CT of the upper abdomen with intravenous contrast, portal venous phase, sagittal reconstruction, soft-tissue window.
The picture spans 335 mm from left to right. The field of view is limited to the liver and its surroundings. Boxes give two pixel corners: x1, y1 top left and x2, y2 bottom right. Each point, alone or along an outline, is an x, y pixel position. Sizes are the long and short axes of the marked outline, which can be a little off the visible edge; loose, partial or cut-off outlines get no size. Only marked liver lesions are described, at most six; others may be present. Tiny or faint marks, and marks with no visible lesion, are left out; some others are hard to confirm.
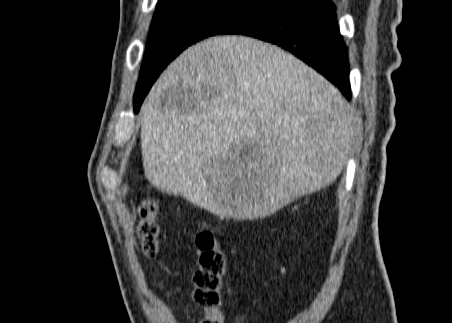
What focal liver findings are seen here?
One marked liver lesion appears as two separate parts on this plane. (1a) 5.9 x 4.8 cm poorly enhancing, hypoattenuating part in the right liver lobe, outline 242,137 252,139 258,143 263,156 263,171 267,182 267,189 262,203 254,205 247,213 238,215 237,213 232,213 226,209 217,207 211,201 206,189 202,166 213,152 228,148 230,143. (1b) Hypoattenuating part, in the right hepatic lobe, at (176, 97).
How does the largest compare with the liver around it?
Part 1a's attenuation is about 50 HU; the adjacent liver is about 85 HU.